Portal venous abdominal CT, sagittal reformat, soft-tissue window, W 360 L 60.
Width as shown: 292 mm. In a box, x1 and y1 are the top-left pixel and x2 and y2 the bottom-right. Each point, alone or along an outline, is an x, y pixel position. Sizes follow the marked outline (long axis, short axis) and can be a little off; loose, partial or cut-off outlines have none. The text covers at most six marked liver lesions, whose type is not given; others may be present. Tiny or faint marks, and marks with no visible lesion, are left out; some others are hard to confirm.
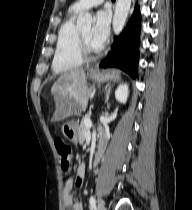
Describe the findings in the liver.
This plane shows a large hypoattenuating lesion in the left hepatic lobe.
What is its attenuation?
It measures about 60 HU against about 105 HU in the liver around it. It could be a cluster of lesions or two adjacent lesions that have merged.
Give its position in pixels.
Location on the image: (66, 105).